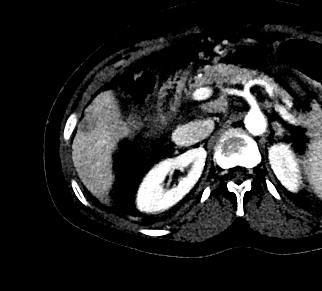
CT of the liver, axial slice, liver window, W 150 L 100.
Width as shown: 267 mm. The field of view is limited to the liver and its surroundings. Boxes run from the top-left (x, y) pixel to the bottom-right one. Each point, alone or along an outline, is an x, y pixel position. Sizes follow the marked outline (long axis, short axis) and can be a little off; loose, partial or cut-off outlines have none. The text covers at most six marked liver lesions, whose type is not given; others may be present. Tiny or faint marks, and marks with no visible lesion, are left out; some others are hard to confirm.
On this image: There is a rounded hypoattenuating lesion in the right liver lobe. It is larger on the slices above. It is hypoattenuating to the liver parenchyma by about 25 HU (85 versus 110 HU). Location on the image: (87, 125).
Conclusion: Rounded hypoattenuating lesion in the right liver lobe on this slice.